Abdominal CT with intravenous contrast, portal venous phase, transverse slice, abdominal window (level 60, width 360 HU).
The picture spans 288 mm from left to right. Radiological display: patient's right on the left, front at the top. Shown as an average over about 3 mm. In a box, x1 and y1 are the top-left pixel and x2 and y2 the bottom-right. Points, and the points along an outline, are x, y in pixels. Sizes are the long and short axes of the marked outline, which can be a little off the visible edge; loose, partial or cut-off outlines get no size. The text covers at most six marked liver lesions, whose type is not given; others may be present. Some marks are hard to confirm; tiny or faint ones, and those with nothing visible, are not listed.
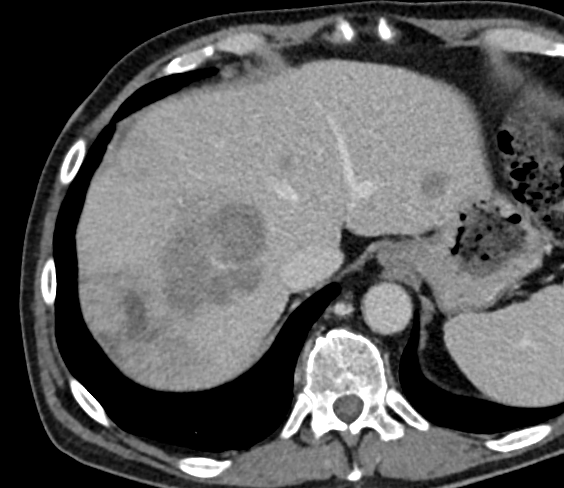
Findings: This slice shows four marked areas, which belong to three liver lesions. (1a) 6.9 x 5.3 cm ovoid hypoattenuating part mostly in the right hepatic lobe, within x1=161 y1=200 x2=267 y2=317. (1b) Hypoattenuating part in the right hepatic lobe, toward the back, at (138, 328). (2) 1.7 x 1.4 cm hypoattenuating lesion in the left hepatic lobe, within x1=420 y1=171 x2=450 y2=198. (3) 0.8 cm hypoattenuating lesion in the liver, within x1=280 y1=156 x2=292 y2=170. At this size, lesion 3 is too small to characterize. Part 1a's attenuation is about 65 HU; the adjacent liver is about 100 HU.
Conclusion: Multiple liver lesions in both lobes. All are hypoattenuating to the liver.